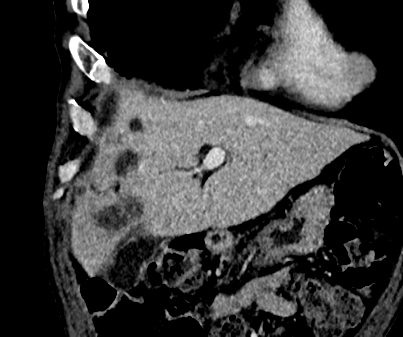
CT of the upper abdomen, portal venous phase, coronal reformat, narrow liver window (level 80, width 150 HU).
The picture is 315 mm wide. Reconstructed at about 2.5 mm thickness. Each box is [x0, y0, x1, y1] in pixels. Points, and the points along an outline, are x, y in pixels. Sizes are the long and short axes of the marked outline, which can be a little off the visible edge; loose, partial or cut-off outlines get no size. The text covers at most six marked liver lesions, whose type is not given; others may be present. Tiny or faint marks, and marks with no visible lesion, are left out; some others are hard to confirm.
FINDINGS: There are four marked areas on this plane; they are parts of two liver lesions. (1a) Poorly enhancing, hypoattenuating part in the right liver lobe, at (113, 217). This plane passes near its edge. (1b) Hypoattenuating, poorly enhancing part in the right lobe, at (127, 161). This plane passes near its edge. (2) Rounded hypoattenuating lesion, 12 by 11 mm, in the liver, within [129, 118, 142, 131]. (1c) Hypoattenuating part, in the right liver lobe, at (78, 191). This plane passes near its edge. Part 1a measures about 40 HU against about 80 HU in the liver around it.
Impression: Multiple liver lesions. All are hypoattenuating to the liver.